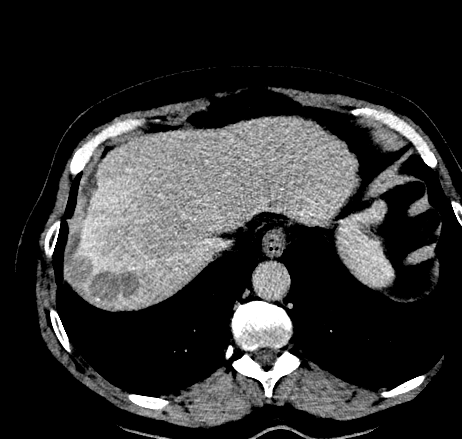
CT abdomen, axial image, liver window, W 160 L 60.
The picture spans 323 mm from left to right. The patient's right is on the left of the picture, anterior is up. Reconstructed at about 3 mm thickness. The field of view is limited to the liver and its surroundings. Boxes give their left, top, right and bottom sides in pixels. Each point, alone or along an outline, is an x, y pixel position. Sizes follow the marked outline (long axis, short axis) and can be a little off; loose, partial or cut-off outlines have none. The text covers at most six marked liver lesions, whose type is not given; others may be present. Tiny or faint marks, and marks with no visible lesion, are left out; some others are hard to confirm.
Findings: Lobulated hypoattenuating mass lesion in the right lobe, posteriorly, about 53 by 22 mm overall. Its attenuation is about 60 HU; the adjacent liver is about 85 HU. It may consist of adjoining lesions. Outline: (74, 258) (84, 258) (88, 260) (91, 264) (93, 274) (105, 271) (112, 273) (131, 272) (137, 276) (139, 286) (136, 292) (129, 296) (121, 296) (112, 301) (100, 301) (90, 294) (88, 280) (75, 281) (70, 277) (68, 273) (68, 262).
Conclusion: Lobulated hypoattenuating mass lesion in the right lobe, up to 5.3 cm here.